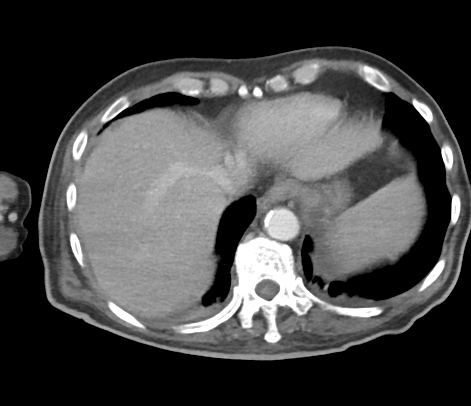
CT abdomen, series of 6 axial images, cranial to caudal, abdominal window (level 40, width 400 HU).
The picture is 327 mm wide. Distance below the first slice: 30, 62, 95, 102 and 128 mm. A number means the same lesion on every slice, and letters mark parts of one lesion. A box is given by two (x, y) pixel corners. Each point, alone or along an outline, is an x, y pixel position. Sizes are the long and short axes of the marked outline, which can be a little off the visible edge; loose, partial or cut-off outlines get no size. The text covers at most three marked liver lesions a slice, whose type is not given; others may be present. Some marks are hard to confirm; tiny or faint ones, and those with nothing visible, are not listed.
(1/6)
No marked lesion here.
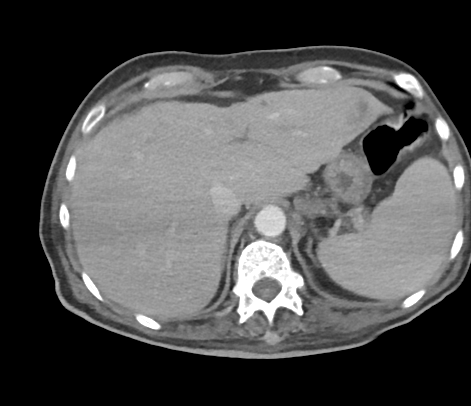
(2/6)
(1) There is a hypoattenuating focal lesion in the left hepatic lobe, measuring about 19 x 11 mm. Its attenuation is about 60 HU; the adjacent liver is about 85 HU. Position: (348, 101)-(368, 126).
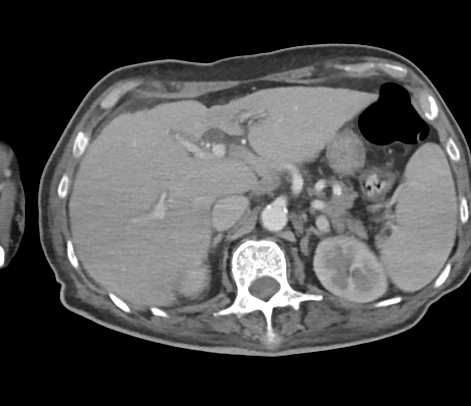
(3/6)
No liver lesion is outlined on this slice.
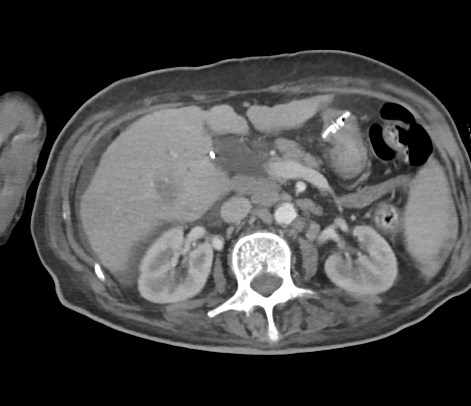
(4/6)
(2) Rounded hypoattenuating focal lesion in the right hepatic lobe, about 21 x 19 mm. It measures about 50 HU against about 80 HU in the liver around it. Location on the image: (155, 175)-(182, 204).
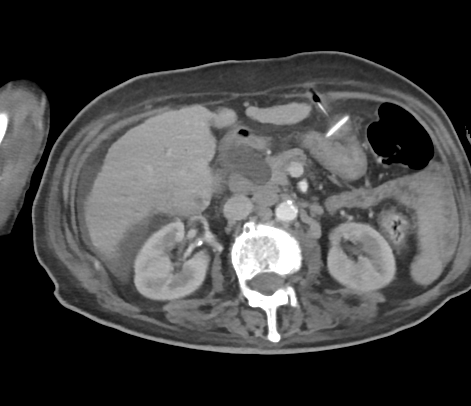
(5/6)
(3) Hypoattenuating lesion in the right hepatic lobe, about 8 x 6 mm. It is too small to characterize. It lies within (194, 196)-(203, 205).
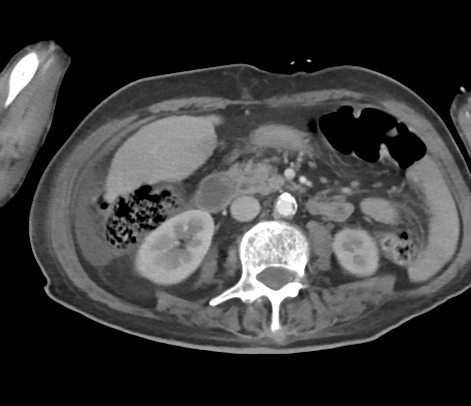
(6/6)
(4) Rounded hypoattenuating focal lesion in the liver, abutting the liver capsule, about 10 x 9 mm. It is hypoattenuating to the liver parenchyma by about 25 HU (55 versus 80 HU). Location on the image: (199, 139)-(213, 152).
Impression: The scan holds four marked liver lesions in both lobes. The largest has a longest axial diameter of 21 mm over all slices, spans 20 mm from top to bottom and holds about 4.1 mL.